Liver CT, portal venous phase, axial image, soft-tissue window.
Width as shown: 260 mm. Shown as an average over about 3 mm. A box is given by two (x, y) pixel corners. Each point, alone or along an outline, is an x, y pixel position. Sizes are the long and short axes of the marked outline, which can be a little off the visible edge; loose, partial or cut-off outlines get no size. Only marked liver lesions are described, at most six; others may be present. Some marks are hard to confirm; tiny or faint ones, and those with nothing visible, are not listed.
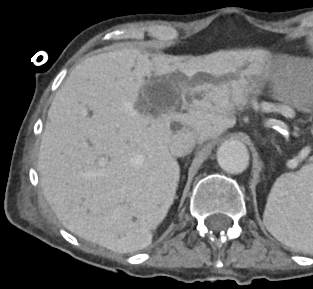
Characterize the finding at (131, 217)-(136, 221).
Hypoattenuating focal lesion in the right hepatic lobe, toward the back, about 0.5 cm. It is too small to characterize.
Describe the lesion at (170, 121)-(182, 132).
Round hypoattenuating lesion in the liver, about 1.1 x 1.0 cm. It is hypoattenuating to the liver parenchyma by about 80 HU (15 versus 95 HU). It is well circumscribed.
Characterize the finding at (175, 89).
Large hypoattenuating lesion in the liver.